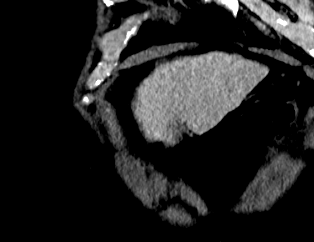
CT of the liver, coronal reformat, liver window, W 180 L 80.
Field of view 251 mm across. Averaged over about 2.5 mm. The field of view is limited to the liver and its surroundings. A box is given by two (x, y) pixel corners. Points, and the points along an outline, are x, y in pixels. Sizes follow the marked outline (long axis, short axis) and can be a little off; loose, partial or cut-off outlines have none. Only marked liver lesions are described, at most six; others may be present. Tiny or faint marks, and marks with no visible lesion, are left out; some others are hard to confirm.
Hypoattenuating lesion in the left liver lobe, abutting the liver capsule. It is hypoattenuating to the liver parenchyma by about 40 HU (50 versus 90 HU). Position: (177, 126).